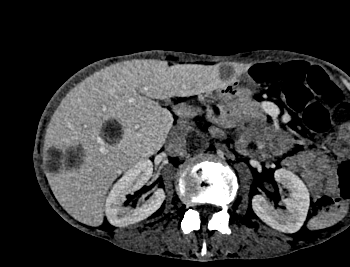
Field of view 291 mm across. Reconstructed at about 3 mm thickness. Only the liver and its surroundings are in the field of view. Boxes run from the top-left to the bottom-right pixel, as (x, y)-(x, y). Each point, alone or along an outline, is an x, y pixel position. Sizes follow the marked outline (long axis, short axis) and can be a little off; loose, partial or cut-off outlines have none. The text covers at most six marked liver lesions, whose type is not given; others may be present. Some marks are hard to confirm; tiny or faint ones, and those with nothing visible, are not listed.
Abdominal CT, transverse slice, liver window.
Three marked liver lesions are seen on this slice. (1) Oval hypoattenuating lesion, 3.7 x 2.2 cm, in the right lobe, outline (74, 145) (81, 145) (84, 151) (83, 162) (78, 168) (75, 169) (64, 168) (55, 173) (48, 172) (44, 168) (43, 155) (49, 148) (54, 147) (58, 149) (64, 149). (2) 2.2 x 1.9 cm rounded hypoattenuating focal lesion in the right liver lobe, outline (109, 119) (117, 120) (122, 127) (121, 138) (114, 144) (109, 144) (105, 142) (100, 135) (100, 129) (103, 123). (3) 1.5 x 1.4 cm rounded hypoattenuating lesion in the left lobe, outline (224, 64) (228, 64) (232, 66) (234, 70) (234, 74) (228, 80) (223, 80) (219, 76) (219, 67). Lesion 1 is hypoattenuating to the liver parenchyma by about 40 HU (55 versus 95 HU).